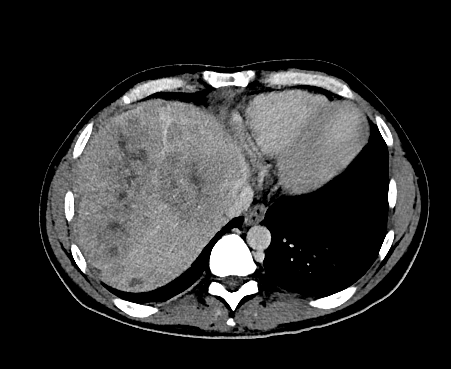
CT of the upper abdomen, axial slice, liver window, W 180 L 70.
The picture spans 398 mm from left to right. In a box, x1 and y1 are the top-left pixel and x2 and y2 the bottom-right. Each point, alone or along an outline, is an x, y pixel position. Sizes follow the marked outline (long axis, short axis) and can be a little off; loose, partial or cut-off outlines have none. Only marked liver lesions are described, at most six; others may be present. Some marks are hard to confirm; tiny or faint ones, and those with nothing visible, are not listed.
- Findings: Two marked liver lesions are seen on this slice. (1) Large heterogeneous lesion in the liver, at (121, 172). (2) 12 x 10 mm round hypoattenuating focal lesion in the right lobe, posteriorly, outline 133,278 140,278 142,280 142,285 138,288 131,287 130,281.
- Appearance: Lesion 1 could be a cluster of lesions or two adjacent lesions that have merged.
- Impression: Multiple liver lesions in both lobes.